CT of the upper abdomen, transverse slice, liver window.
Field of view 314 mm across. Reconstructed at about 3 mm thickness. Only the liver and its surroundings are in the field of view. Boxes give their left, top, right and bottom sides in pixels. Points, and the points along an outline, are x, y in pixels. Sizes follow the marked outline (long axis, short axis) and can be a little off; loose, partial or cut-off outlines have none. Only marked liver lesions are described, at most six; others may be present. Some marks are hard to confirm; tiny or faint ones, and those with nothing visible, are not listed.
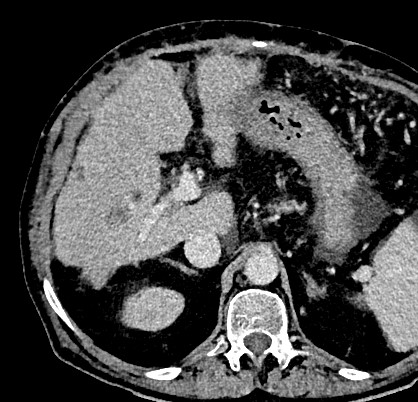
This slice shows two marked areas that join into one lesion outside it. (1a) Hypoattenuating part, in the right lobe, at (119, 214). It is larger on the slices above. (1b) Hypoattenuating part in the right liver lobe, at (137, 196). This slice passes near its lower end. Part 1a is hypoattenuating to the liver parenchyma by about 30 HU (35 versus 65 HU).